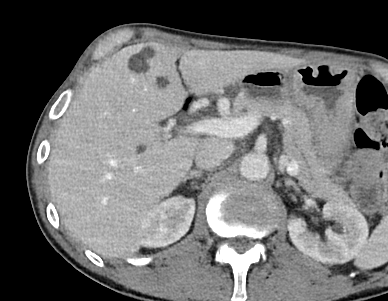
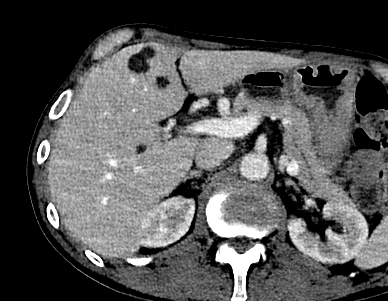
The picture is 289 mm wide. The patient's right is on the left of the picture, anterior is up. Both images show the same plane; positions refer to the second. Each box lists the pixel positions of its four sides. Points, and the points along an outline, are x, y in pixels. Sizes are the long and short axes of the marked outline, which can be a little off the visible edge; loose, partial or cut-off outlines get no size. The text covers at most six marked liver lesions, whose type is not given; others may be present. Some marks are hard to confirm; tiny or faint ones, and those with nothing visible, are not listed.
Abdominal CT, portal venous phase, axial slice, shown in an abdominal window and a narrow liver window.
This slice shows three marked liver lesions. (1) Hypoattenuating focal lesion, 23 by 16 mm, in the liver, outline (145, 47) (151, 47) (154, 50) (154, 55) (148, 59) (148, 69) (146, 71) (135, 72) (129, 68) (129, 60) (133, 55) (139, 53). (2) Round hypoattenuating focal lesion, 10 by 9 mm, in the liver, outline (159, 76) (167, 78) (168, 84) (165, 87) (161, 88) (157, 85) (156, 80). (3) Hypoattenuating lesion, 8 by 6 mm, in the right liver lobe, outline (139, 145) (143, 145) (145, 147) (142, 152) (137, 152) (136, 150) (137, 146). Lesion 3 is too small to characterize. Lesion 1 measures about 10 HU against about 115 HU in the liver around it. Its margin is well defined.